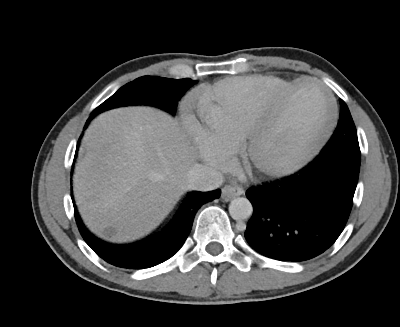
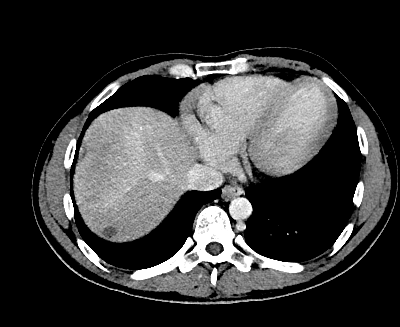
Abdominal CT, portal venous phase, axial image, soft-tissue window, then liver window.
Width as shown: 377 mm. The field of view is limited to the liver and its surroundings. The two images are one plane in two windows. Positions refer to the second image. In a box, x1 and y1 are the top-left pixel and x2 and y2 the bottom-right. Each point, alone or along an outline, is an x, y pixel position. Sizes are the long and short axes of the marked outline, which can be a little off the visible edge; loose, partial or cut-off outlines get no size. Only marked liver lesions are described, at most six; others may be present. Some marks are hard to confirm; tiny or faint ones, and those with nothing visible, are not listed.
Description: There is a hypoattenuating focal lesion in the right lobe. Position: (110, 231).
Summary: Hypoattenuating focal lesion in the right lobe on this slice.